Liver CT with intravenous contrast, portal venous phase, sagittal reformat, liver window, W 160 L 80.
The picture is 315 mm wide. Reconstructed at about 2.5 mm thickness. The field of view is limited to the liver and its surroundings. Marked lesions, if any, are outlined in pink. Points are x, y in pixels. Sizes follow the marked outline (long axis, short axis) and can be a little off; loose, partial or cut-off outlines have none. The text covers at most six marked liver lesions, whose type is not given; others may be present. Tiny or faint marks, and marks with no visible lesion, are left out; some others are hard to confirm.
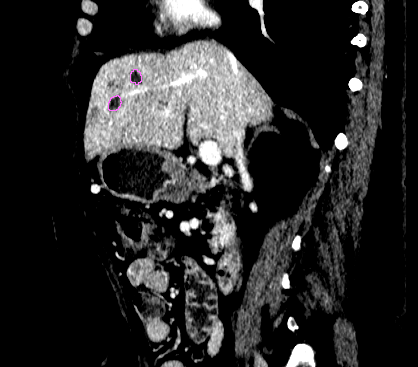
Findings: This plane shows two marked liver lesions. (1) 11 by 8 mm ovoid hypoattenuating lesion in the left hepatic lobe, at (115, 102). (2) 10 by 8 mm ovoid hypoattenuating lesion in the left lobe, at (135, 76). Lesion 1's attenuation is about 25 HU; the adjacent liver is about 115 HU. It is well circumscribed.
Summary: Two liver lesions in the left lobe, the largest 1.1 cm on this plane.